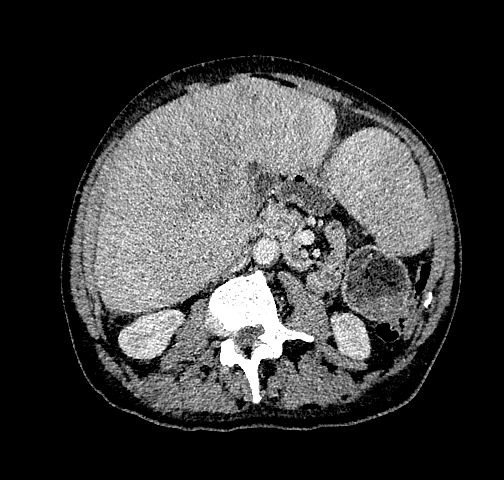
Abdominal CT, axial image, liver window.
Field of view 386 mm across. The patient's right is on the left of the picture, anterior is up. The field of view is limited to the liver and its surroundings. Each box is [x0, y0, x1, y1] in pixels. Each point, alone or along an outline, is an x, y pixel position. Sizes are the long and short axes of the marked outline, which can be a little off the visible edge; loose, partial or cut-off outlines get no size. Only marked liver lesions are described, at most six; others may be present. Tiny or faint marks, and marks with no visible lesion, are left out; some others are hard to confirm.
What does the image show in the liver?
This slice shows at least two marked liver lesions. (1) Slightly hypoattenuating lesion, in the left hepatic lobe, at (241, 91). (2) Hypoattenuating focal lesion, 5 mm, in the left hepatic lobe, within [252, 94, 257, 100]. Lesion 2 is too small to characterize.
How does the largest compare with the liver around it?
Lesion 1's attenuation is about 50 HU; the adjacent liver is about 65 HU.